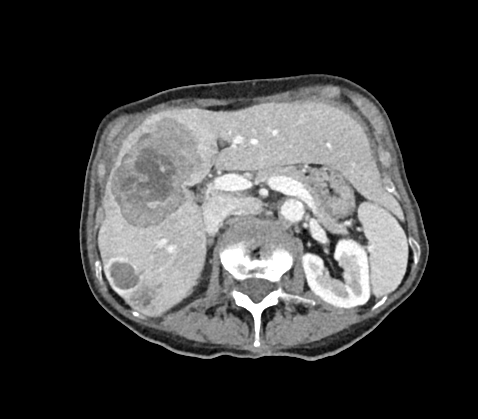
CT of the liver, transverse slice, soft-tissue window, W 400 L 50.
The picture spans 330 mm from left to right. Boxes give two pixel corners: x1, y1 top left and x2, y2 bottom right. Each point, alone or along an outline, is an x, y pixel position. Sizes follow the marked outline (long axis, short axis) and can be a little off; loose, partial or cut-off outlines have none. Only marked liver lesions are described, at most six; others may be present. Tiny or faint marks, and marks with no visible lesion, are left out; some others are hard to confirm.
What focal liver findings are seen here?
Two marked liver lesions are seen on this slice. (1) Ovoid hypoattenuating lesion, 78 by 53 mm, mostly in the right hepatic lobe, outline 162,118 172,119 191,132 196,140 196,149 201,165 186,187 185,200 175,212 157,224 148,226 134,225 125,218 116,200 111,188 112,177 121,163 127,148 139,136 148,132 152,125. (2) Lobulated hypoattenuating lesion, in the right hepatic lobe, posteriorly, at (123, 276). This slice passes near its lower end.
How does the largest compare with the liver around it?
Lesion 1 is hypoattenuating to the liver parenchyma by about 55 HU (90 versus 145 HU). Its attenuation is heterogeneous, from about 30 to 120 HU. It is well defined.